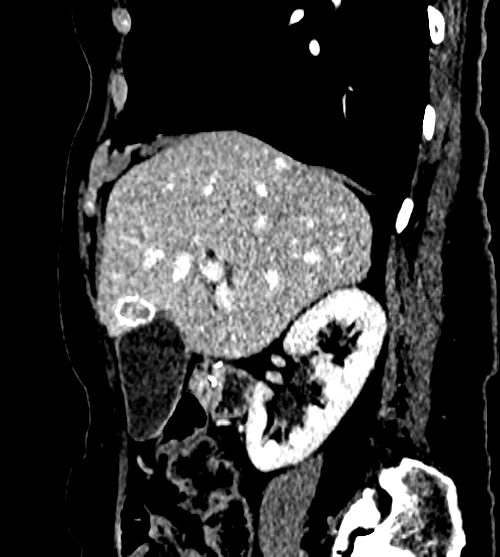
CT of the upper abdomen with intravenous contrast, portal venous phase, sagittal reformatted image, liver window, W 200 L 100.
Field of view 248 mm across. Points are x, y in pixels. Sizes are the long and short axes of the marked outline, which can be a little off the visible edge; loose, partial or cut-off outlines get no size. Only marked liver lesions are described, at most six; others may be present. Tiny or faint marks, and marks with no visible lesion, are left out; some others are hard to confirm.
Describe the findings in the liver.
There is an almost isoattenuating focal lesion in the liver.
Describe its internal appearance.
A markedly hyperattenuating focus of over 300 HU lies within it.
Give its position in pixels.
Location on the image: (132, 312).